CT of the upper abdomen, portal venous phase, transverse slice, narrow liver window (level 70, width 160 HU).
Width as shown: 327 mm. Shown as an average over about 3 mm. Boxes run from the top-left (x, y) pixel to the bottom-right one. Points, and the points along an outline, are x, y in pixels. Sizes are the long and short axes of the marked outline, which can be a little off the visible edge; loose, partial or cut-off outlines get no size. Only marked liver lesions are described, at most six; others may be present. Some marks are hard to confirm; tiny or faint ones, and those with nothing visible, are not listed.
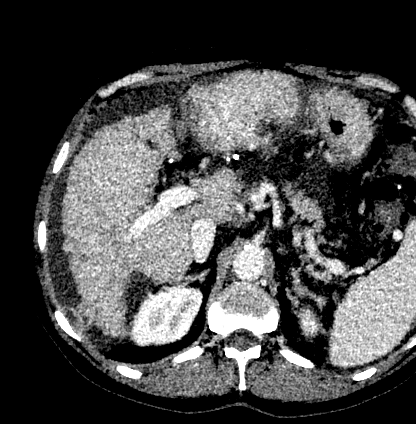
Poorly enhancing, hypoattenuating lesion in the left hepatic lobe. This slice passes near its lower end. It is hypoattenuating to the liver parenchyma by about 60 HU (35 versus 95 HU). Position: (266, 125).